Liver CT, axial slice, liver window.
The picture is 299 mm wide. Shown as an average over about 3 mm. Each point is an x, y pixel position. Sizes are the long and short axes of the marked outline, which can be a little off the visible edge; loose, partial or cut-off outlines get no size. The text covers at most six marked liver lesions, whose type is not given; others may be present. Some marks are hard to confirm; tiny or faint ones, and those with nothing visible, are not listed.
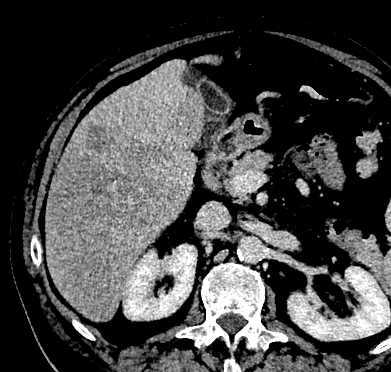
Findings: This slice shows a hypoattenuating focal lesion mostly in the right hepatic lobe, about 24 by 19 mm. It measures about 45 HU against about 65 HU in the liver around it.
IMPRESSION: Hypoattenuating focal lesion, 2.4 cm, mostly in the right hepatic lobe.